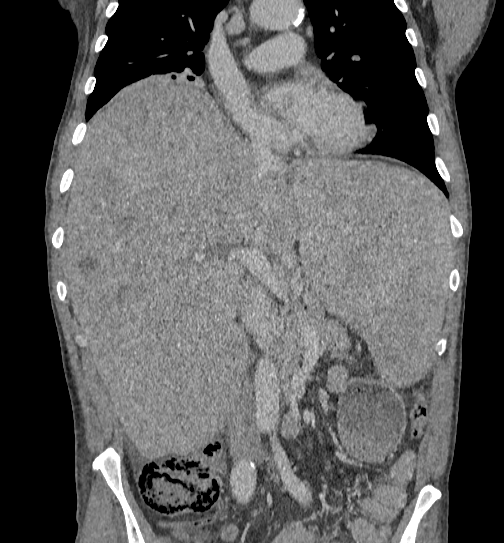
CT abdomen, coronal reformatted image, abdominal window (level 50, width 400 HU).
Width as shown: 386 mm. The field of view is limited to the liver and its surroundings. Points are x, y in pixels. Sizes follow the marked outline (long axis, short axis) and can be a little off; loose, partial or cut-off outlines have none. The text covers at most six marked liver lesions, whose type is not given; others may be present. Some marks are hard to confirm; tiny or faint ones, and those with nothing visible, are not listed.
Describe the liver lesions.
This plane shows at least five marked liver lesions. (1) Lobulated heterogeneous lesion, in the left lobe, at (363, 269). (2) 20 x 17 mm rounded hypoattenuating focal lesion in the right lobe, at (87, 263). (3) Hypoattenuating focal lesion in the right liver lobe, at (119, 295). (4) Hypoattenuating focal lesion in the right lobe, at (127, 223). (5) 8 x 6 mm hypoattenuating lesion in the liver, at (173, 210).
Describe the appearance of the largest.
Lesion 1 may consist of adjoining lesions.